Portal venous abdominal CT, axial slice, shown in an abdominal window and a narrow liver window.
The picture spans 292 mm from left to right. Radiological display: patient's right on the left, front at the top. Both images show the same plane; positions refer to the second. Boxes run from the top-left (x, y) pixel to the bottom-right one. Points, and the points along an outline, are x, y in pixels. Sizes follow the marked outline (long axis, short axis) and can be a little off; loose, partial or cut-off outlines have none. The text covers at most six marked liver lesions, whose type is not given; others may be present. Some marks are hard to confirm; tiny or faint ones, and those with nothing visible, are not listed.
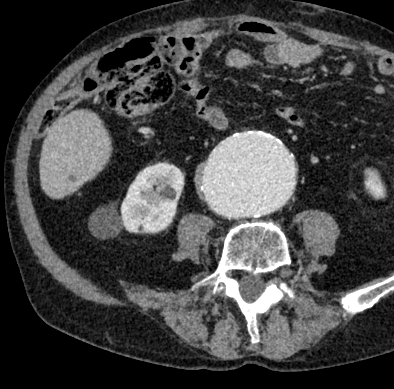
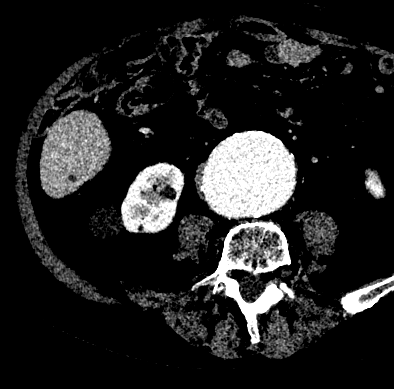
Findings: This slice shows a hypoattenuating focal lesion in the right hepatic lobe, about 6 mm. It is too small to characterize. Its bounding box is (69, 174) to (75, 181).
Conclusion: Hypoattenuating focal lesion in the right hepatic lobe, up to 6 mm here.